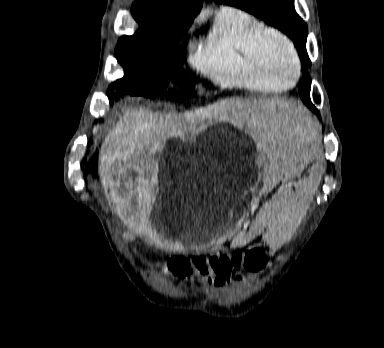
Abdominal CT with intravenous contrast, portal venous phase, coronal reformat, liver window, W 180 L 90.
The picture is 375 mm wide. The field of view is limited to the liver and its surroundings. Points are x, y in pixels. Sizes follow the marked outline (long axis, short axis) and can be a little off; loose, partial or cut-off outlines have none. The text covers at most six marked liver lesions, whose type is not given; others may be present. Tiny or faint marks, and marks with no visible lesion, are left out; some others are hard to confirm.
On this image: Two focal liver lesions are marked on this plane. (1) Large hypoattenuating, poorly enhancing mass mainly in the left lobe, at (206, 181). (2) Lobulated hypoattenuating lesion in the liver, at (125, 185). Lesion 1 measures about 35 HU against about 95 HU in the liver around it.
IMPRESSION: Two liver lesions on this plane.